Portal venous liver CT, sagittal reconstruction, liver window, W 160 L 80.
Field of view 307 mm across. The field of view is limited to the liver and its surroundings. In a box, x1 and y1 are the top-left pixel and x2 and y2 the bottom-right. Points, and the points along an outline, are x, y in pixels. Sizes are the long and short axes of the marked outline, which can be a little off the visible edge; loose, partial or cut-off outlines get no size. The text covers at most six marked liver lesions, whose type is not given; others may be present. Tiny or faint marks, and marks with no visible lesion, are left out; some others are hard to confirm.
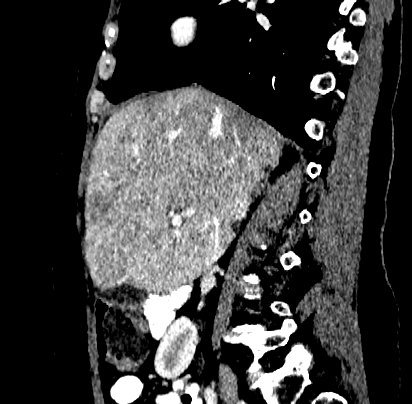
Three focal liver lesions are marked on this plane. (1) Slightly hypoattenuating lesion, in the left liver lobe, at (103, 208). (2) 0.9 cm hypoattenuating focal lesion in the liver, outline 235,221 239,221 240,223 242,223 241,230 233,230 232,223 234,223. (3) Hypoattenuating focal lesion, in the left liver lobe, at (123, 138). Only its margin lies in this plane. Lesion 1 is hypoattenuating to the liver parenchyma by about 15 HU (85 versus 100 HU).